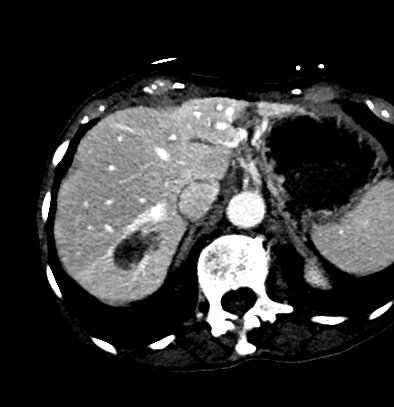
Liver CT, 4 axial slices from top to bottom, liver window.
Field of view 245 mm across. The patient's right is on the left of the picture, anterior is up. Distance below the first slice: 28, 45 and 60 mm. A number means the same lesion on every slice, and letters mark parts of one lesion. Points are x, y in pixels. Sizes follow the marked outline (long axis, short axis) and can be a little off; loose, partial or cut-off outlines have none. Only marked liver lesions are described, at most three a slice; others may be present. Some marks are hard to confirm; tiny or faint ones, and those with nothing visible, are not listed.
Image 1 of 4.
Two marked liver lesions are seen on this slice. (1) 32 x 18 mm ovoid hypoattenuating mass lesion in the right liver lobe, at (128, 253). (2) 18 x 10 mm ovoid hypoattenuating focal lesion in the left liver lobe, at (245, 116). Lesion 1's attenuation is about 60 HU; the adjacent liver is about 145 HU. Its attenuation is heterogeneous, from about 35 to 95 HU.
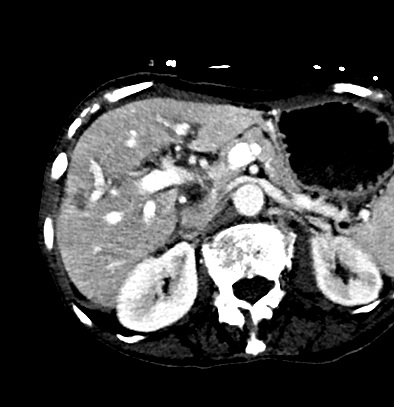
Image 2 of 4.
(3) A round hypoattenuating lesion is seen in the liver; it measures about 10 x 9 mm on this slice. It measures about 100 HU against about 140 HU in the liver around it. Position: (80, 199).
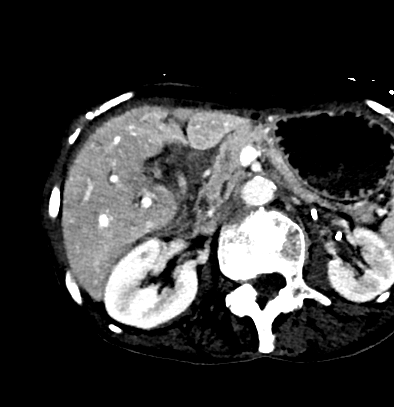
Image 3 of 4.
No focal liver lesion is marked on this slice. The liver measures about 140 HU.
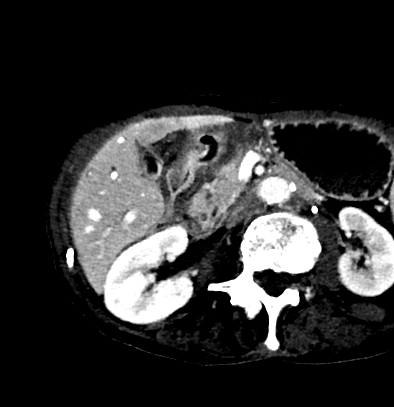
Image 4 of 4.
No liver lesion is outlined on this slice. The liver measures about 140 HU.
Summary: Three marked liver lesions are seen on these slices in both lobes. The largest is 2.9 x 2.3 x 2.0 cm in extent (transverse x anteroposterior x craniocaudal), about 6.2 mL.